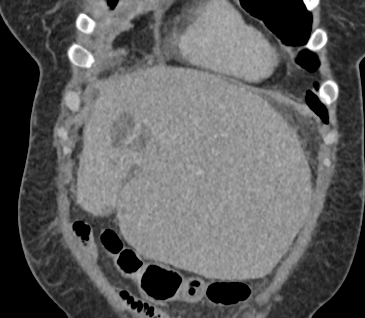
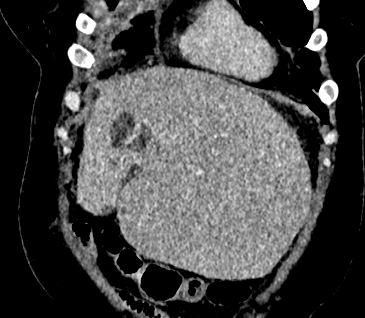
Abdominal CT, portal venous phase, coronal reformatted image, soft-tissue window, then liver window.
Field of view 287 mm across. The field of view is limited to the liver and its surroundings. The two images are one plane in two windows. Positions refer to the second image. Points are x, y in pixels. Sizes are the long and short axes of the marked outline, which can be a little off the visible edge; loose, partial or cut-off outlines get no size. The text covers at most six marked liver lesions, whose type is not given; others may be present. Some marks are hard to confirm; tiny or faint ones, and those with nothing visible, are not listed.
On this image: There is a rounded hypoattenuating lesion in the liver, measuring about 3.2 x 3.0 cm. It is hypoattenuating to the liver parenchyma by about 30 HU (50 versus 80 HU). It enhances only in part, measuring from about 25 to 95 HU.
IMPRESSION: Rounded hypoattenuating lesion in the liver, 3.2 cm on this plane.